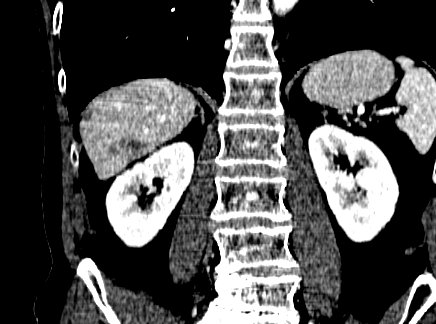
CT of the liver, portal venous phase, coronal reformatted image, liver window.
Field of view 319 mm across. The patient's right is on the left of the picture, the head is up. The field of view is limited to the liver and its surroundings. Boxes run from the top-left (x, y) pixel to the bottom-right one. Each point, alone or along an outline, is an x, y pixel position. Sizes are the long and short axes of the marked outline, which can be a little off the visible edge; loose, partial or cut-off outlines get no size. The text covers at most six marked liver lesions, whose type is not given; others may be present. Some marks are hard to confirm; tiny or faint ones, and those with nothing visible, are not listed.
Findings: Two focal liver lesions are marked on this plane. (1) Lobulated hypoattenuating, poorly enhancing lesion, 26 by 12 mm overall, in the right hepatic lobe, outline 123,138 136,139 143,144 142,150 138,151 137,153 133,153 132,151 110,153 110,147 118,144. (2) Hypoattenuating lesion, 4 mm, in the right lobe, outline 86,115 89,115 89,119 86,119. At this size, lesion 2 is too small to characterize. Lesion 1 is hypoattenuating to the liver parenchyma by about 45 HU (60 versus 105 HU). It could be a cluster of lesions or two adjacent lesions that have merged.
IMPRESSION: Multiple liver lesions in the right lobe, up to 2.6 cm here.